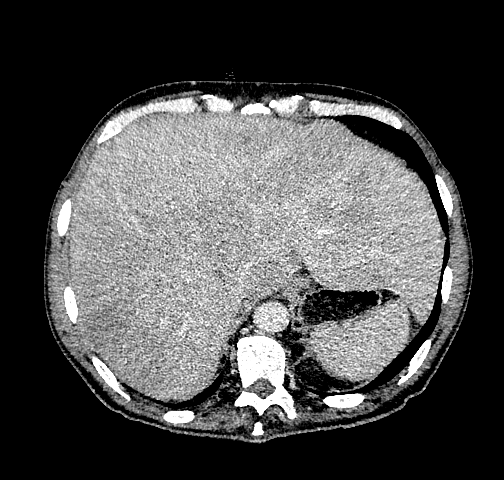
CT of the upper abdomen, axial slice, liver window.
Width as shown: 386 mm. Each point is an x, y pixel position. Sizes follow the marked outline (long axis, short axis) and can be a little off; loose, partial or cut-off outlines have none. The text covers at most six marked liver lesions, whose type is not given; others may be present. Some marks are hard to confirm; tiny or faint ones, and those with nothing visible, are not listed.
- Findings: At least three marked liver lesions are seen on this slice. (1) Mildly hypoattenuating lesion in the right lobe, toward the back, at (106, 327). (2) Faintly hypoattenuating lesion in the left lobe, at (359, 212). (3) Hypoattenuating lesion, in the liver, at (219, 274).
- Appearance: Lesion 1 measures about 50 HU against about 60 HU in the liver around it.
- Impression: Multiple liver lesions in both lobes. All are hypoattenuating to the liver.